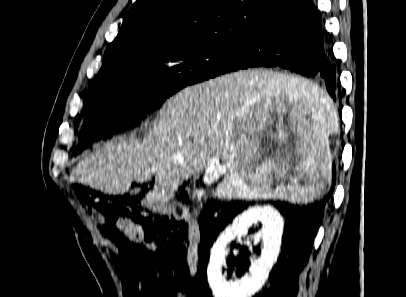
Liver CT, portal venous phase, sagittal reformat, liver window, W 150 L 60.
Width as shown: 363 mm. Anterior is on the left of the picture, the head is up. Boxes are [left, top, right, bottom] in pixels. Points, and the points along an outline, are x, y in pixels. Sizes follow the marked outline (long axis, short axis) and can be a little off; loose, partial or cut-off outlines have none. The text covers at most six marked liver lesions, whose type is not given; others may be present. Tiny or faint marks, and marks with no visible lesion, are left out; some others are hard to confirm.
- Findings: Large hypoattenuating lesion in the right liver lobe.
- Appearance: It is hypoattenuating to the liver parenchyma by about 25 HU (70 versus 95 HU).
- Position: (278, 151).
- Impression: Large hypoattenuating lesion in the right liver lobe on this plane.